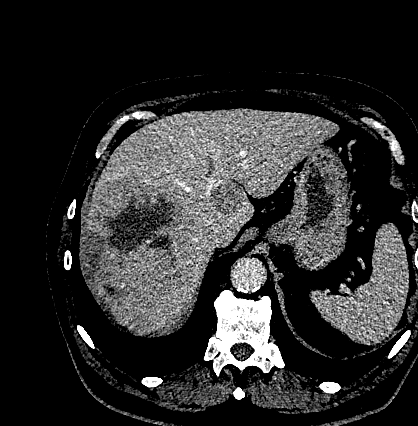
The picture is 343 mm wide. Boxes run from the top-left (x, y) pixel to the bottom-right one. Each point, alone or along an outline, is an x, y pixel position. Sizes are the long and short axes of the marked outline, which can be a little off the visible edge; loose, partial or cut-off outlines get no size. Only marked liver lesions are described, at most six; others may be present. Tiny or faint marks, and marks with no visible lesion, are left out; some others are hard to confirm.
Portal venous liver CT, transverse slice, narrow liver window (level 80, width 160 HU).
FINDINGS: Two marked liver lesions are seen on this slice. (1) Large mass with heterogeneous contrast enhancement mostly in the right hepatic lobe, at (142, 246). (2) 27 x 26 mm hypoattenuating focal lesion in the left liver lobe, outline 225,184 233,184 237,186 241,190 243,196 243,199 239,207 235,211 228,214 224,214 218,211 211,201 212,190 220,185. Lesion 1 is partially enhancing, ranging from about 20 to 95 HU.
Impression: Two liver lesions in both lobes on this slice.